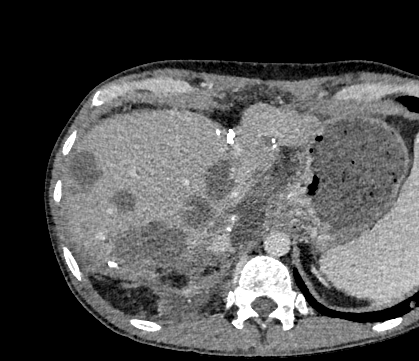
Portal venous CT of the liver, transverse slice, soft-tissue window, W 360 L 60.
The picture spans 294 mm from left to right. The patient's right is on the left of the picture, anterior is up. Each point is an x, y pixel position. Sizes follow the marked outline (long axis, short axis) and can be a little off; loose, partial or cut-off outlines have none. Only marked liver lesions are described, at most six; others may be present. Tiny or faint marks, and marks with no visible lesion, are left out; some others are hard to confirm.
- Findings: This slice shows three marked liver lesions. (1) Poorly enhancing, hypoattenuating lesion mainly in the right lobe, 10.5 x 3.8 cm overall, at (161, 244). (2) Poorly enhancing, hypoattenuating lesion, 3.2 x 2.6 cm, in the right hepatic lobe, at (82, 171). (3) 1.7 x 1.5 cm rounded hypoattenuating focal lesion in the right liver lobe, at (124, 201).
- Appearance: Lesion 1's attenuation is about 35 HU; the adjacent liver is about 90 HU. It may consist of adjoining lesions.
- Impression: Multiple liver lesions in the right lobe, up to 10.5 cm here. All are hypoattenuating to the liver.